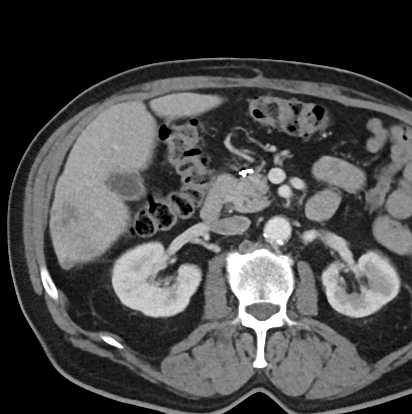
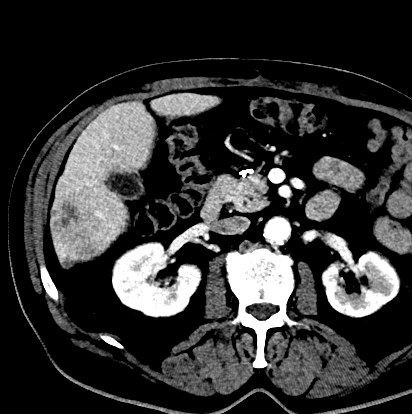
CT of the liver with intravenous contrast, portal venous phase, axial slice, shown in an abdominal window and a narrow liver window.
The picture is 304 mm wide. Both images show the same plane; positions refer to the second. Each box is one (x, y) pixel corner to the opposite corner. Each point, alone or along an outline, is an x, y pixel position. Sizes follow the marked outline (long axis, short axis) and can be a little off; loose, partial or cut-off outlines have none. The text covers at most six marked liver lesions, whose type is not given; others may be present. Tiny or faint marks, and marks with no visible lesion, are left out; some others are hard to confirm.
FINDINGS: This slice shows a hypoattenuating lesion in the right liver lobe. This slice passes near its lower end. Its attenuation is about 60 HU; the adjacent liver is about 95 HU. Location on the image: (69, 214).
Impression: Hypoattenuating lesion in the right liver lobe.